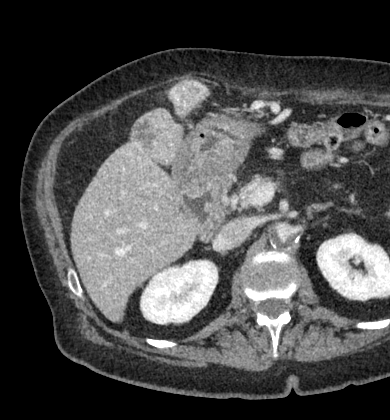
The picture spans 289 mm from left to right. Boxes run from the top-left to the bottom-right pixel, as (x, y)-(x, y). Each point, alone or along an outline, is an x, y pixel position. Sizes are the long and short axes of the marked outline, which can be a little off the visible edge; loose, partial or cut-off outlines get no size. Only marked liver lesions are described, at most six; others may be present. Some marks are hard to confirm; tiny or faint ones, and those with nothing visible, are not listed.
CT of the upper abdomen, portal venous phase, axial slice, soft-tissue window.
- Findings: This slice shows a poorly enhancing, hypoattenuating lesion in the right liver lobe, toward the front, subcapsular, about 22 by 18 mm.
- Appearance: Its attenuation is about 60 HU; the adjacent liver is about 120 HU.
- Position: Its outline runs through (143, 119) (148, 120) (153, 130) (157, 132) (156, 138) (152, 142) (150, 147) (144, 147) (134, 137) (134, 127) (138, 121).
- Impression: Poorly enhancing, hypoattenuating lesion, 2.2 cm, in the right liver lobe.